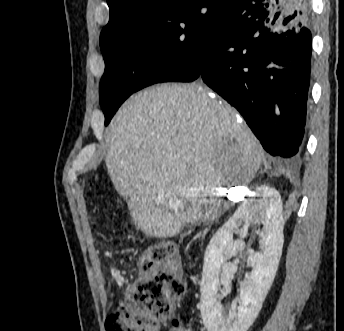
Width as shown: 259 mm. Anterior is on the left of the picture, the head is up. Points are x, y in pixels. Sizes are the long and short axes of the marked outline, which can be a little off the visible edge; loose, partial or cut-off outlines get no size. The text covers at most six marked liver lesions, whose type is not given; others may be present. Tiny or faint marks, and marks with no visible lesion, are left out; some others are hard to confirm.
CT of the upper abdomen with intravenous contrast, portal venous phase, sagittal reconstruction, soft-tissue window.
A hypoattenuating mass lesion is seen in the right lobe, toward the back. It measures about 65 HU against about 90 HU in the liver around it. Position: (227, 151).